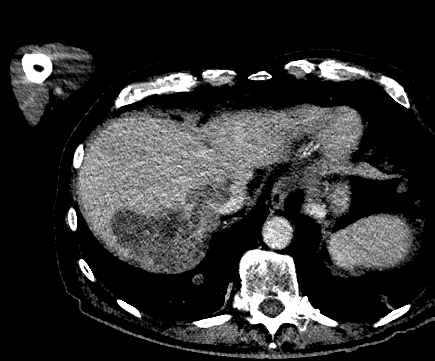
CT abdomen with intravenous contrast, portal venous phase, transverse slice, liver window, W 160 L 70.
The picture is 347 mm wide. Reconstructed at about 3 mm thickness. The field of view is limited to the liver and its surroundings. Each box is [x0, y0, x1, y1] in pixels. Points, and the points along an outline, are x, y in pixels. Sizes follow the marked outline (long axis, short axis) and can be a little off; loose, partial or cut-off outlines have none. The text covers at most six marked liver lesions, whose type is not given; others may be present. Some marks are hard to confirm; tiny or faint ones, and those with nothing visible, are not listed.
Findings: This slice shows a large poorly enhancing, hypoattenuating lesion mostly in the right hepatic lobe. Its attenuation is about 40 HU; the adjacent liver is about 80 HU. It may consist of adjoining lesions. It lies at (170, 236).
Conclusion: Large poorly enhancing, hypoattenuating lesion mostly in the right hepatic lobe.